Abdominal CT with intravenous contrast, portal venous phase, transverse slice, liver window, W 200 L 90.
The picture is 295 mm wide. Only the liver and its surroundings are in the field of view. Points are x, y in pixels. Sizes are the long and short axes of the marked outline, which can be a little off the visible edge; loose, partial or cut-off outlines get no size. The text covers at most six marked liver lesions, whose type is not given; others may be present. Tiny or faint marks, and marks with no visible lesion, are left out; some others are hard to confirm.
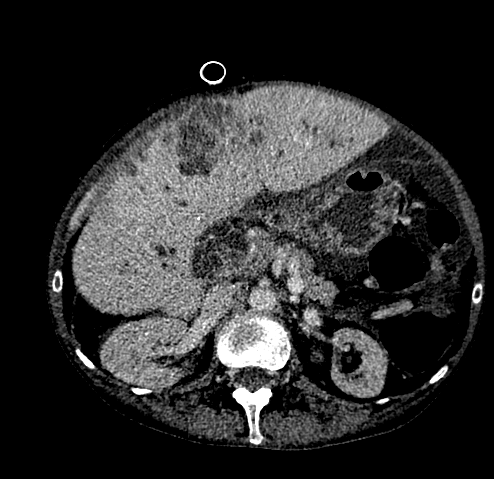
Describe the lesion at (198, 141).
Large hypoattenuating lesion mostly in the left hepatic lobe. It measures about 60 HU against about 100 HU in the liver around it. It is partially enhancing, ranging from about 30 to 100 HU. It may consist of adjoining lesions.
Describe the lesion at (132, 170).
Hypoattenuating lesion in the liver.